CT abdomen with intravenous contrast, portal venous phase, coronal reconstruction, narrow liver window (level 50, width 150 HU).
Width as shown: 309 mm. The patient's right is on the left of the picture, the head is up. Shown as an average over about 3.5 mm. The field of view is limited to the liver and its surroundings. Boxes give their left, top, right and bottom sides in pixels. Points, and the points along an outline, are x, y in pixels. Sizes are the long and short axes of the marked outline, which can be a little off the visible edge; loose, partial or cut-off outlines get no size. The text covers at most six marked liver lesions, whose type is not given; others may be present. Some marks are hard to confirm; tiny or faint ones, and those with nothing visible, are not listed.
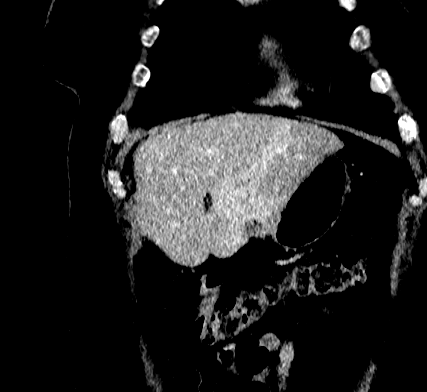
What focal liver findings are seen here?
Hypoattenuating focal lesion in the left hepatic lobe, about 10 x 9 mm.
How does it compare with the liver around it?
It measures about 30 HU against about 80 HU in the liver around it.
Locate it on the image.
Position: left=246, top=221, right=258, bottom=232.